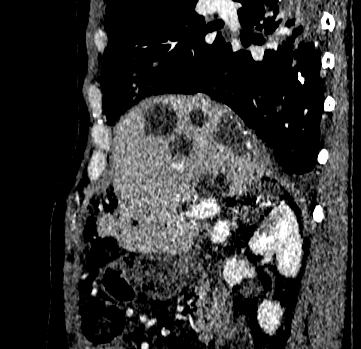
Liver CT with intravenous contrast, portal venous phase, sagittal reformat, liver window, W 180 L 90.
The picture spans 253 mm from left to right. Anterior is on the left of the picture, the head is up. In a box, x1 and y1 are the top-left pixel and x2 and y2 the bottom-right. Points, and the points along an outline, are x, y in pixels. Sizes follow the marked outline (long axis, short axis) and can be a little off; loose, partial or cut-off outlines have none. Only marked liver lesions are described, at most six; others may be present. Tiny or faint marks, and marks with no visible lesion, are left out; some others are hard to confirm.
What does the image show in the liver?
This plane shows five marked areas, which belong to four liver lesions. (1a) Lobulated poorly enhancing, hypoattenuating part in the liver, 46 by 26 mm overall, outline 153,101 162,101 163,103 168,104 175,111 177,117 176,130 178,133 184,134 192,145 191,152 187,156 173,156 168,139 152,136 151,134 145,132 143,111 144,108. (2) 31 by 21 mm oval poorly enhancing, hypoattenuating mass lesion in the right hepatic lobe, posteriorly, subcapsular, outline 224,114 231,114 239,120 245,137 246,150 244,153 239,154 225,144 217,142 215,139 214,130 216,124. (1b) Round hypoattenuating part, 24 by 20 mm, in the right hepatic lobe, outline 206,173 221,173 225,175 228,183 227,193 221,197 218,197 217,199 214,197 199,196 196,192 196,185 201,175. (3) Hypoattenuating focal lesion, 14 by 13 mm, in the liver, outline 196,108 199,108 203,111 206,116 205,123 202,126 194,126 190,123 190,113. (4) Hypoattenuating lesion, in the liver, at (134, 224). Only its margin lies in this plane.
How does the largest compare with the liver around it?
Part 1a's attenuation is about 35 HU; the adjacent liver is about 95 HU. It may consist of adjoining lesions.